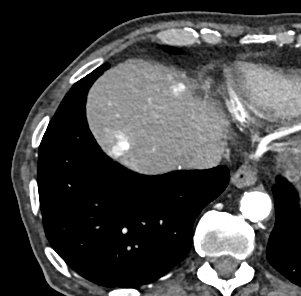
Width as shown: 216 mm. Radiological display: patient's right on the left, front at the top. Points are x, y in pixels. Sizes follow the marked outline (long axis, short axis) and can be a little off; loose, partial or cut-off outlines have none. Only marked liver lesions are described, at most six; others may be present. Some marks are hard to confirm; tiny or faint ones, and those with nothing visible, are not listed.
CT of the liver, axial slice, soft-tissue window.
This slice shows two marked liver lesions. (1) 1.7 x 1.0 cm hyperattenuating lesion in the right hepatic lobe, at (123, 145). (2) Hyperattenuating lesion, in the liver, at (181, 87). This slice passes near its upper end. Lesion 1 measures about 200 HU against about 80 HU in the liver around it.